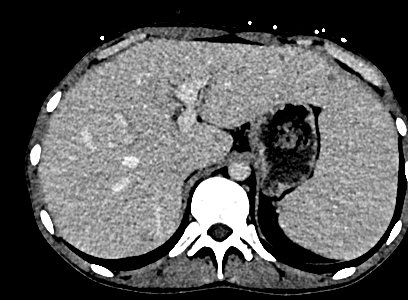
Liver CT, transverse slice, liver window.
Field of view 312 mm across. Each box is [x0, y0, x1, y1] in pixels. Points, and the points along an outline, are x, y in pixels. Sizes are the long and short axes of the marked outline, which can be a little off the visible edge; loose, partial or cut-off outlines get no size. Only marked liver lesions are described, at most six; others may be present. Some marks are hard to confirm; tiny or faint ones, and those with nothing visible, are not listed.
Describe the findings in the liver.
There is a hypoattenuating focal lesion in the left lobe, measuring about 6 mm. It is too small to characterize.
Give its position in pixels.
Position: [328, 75, 334, 81].